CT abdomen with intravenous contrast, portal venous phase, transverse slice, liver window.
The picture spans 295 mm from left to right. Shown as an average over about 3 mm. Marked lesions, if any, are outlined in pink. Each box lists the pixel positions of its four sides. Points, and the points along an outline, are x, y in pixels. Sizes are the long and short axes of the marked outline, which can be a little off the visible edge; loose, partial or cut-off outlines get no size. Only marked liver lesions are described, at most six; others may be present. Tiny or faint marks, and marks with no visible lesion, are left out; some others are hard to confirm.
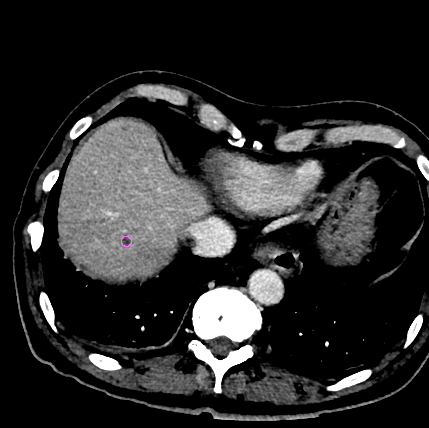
There is a hypoattenuating lesion in the right lobe, measuring about 6 mm. At this size it is too small to characterize.